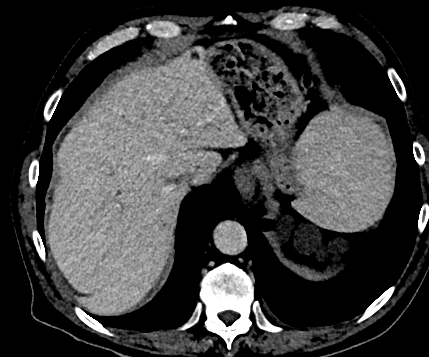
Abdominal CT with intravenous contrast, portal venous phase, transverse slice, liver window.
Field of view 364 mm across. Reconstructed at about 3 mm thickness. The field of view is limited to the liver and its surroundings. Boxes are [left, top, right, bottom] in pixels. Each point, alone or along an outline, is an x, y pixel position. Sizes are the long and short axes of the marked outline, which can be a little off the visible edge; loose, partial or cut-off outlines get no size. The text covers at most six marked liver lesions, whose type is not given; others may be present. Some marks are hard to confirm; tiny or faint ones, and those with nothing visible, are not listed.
On this image: A hypoattenuating lesion is seen in the left hepatic lobe; it measures about 0.9 cm on this slice. It is too small to characterize. Outline: 193,51 196,51 198,53 199,55 198,59 191,58 190,54.
IMPRESSION: Hypoattenuating lesion, 9 mm, in the left hepatic lobe.